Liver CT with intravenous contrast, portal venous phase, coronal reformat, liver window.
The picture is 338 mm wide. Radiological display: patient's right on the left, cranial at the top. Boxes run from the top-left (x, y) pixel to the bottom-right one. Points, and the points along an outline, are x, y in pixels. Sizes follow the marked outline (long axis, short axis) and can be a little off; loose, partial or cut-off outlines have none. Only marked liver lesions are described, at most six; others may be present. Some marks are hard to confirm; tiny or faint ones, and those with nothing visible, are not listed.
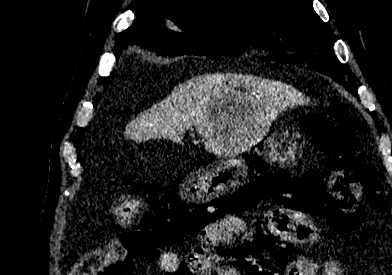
{"findings": "This plane shows a large mildly hypoattenuating lesion in the left lobe.", "appearance": "It measures about 70 HU against about 85 HU in the liver around it.", "position": "(230, 111).", "impression": "Large mildly hypoattenuating lesion in the left lobe on this plane."}